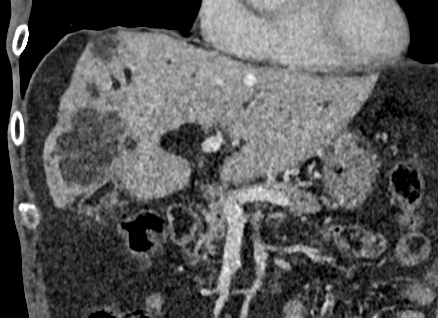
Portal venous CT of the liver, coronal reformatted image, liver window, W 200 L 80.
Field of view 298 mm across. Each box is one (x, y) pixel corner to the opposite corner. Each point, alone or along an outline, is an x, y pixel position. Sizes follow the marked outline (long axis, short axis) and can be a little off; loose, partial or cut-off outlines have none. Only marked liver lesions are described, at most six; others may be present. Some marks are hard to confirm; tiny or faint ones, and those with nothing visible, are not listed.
This plane shows three marked liver lesions. (1) Large hypoattenuating, poorly enhancing mass lesion in the right lobe, at (91, 149). (2) Round hypoattenuating, poorly enhancing lesion in the right lobe, at (104, 46). Only its margin lies in this plane. (3) Ovoid hypoattenuating focal lesion, 11 x 7 mm, in the right liver lobe, within (87, 84) to (99, 98). Lesion 1 measures about 45 HU against about 90 HU in the liver around it.